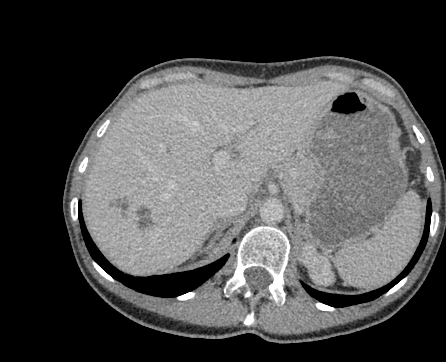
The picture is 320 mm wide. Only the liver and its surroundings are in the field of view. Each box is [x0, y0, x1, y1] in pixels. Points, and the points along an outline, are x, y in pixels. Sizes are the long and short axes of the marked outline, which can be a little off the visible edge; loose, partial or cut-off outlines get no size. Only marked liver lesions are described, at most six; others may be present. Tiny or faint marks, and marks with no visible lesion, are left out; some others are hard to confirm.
Liver CT with intravenous contrast, portal venous phase, transverse slice, abdominal window (level 40, width 400 HU).
{"findings": "One marked liver lesion appears as two separate parts on this slice. (1a) Hypoattenuating part in the right hepatic lobe, at (142, 216). This slice passes near its upper end. (1b) Oval poorly enhancing, hypoattenuating part in the right lobe, at (122, 204). It is larger on the slices below.", "appearance": "Part 1a is hypoattenuating to the liver parenchyma by about 65 HU (35 versus 100 HU). It is well circumscribed."}